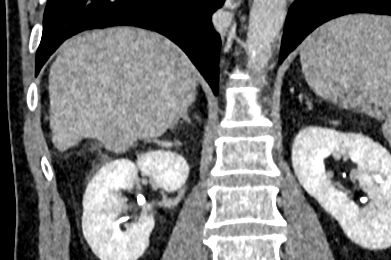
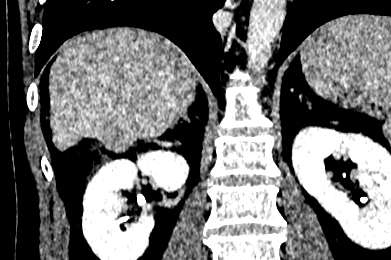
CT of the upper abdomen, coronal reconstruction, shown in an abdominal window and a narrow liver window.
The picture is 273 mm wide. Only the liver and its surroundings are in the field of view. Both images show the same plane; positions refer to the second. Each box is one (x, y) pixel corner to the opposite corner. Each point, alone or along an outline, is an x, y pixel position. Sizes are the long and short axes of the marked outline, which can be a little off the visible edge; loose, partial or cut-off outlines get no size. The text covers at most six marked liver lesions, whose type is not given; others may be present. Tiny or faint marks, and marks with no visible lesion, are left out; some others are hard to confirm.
Faintly hypoattenuating lesion in the right lobe, abutting the liver capsule. It is hypoattenuating to the liver parenchyma by about 10 HU (85 versus 95 HU). It lies at (115, 139).